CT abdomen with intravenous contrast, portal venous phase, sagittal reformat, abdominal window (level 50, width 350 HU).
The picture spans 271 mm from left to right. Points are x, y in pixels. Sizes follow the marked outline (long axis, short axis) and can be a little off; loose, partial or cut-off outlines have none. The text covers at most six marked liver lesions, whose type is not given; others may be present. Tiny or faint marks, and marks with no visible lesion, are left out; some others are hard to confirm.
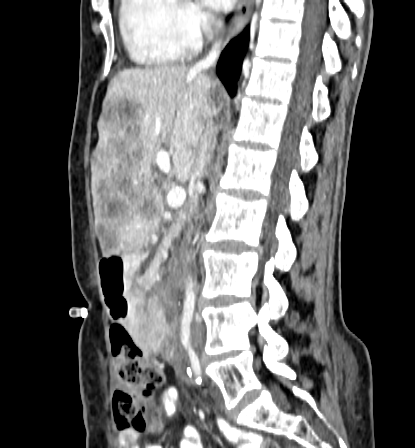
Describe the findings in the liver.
This plane shows a lobulated hypoattenuating lesion mainly in the left lobe, subcapsular, about 103 x 41 mm overall.
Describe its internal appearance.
It measures about 95 HU against about 145 HU in the liver around it. It shows heterogeneous contrast enhancement, from about 55 to 130 HU. It may consist of adjoining lesions.